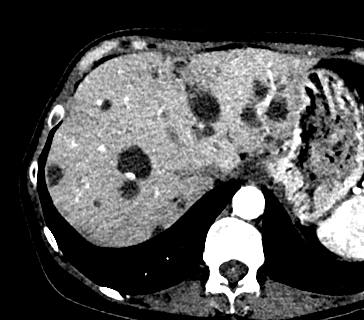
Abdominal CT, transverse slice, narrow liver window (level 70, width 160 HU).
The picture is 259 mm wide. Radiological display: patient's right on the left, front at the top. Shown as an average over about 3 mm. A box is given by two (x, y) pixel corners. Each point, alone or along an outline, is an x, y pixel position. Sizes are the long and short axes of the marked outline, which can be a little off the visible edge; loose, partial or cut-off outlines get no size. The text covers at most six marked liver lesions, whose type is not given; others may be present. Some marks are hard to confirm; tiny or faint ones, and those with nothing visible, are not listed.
Findings: This slice shows at least nine marked liver lesions. (1) Lobulated heterogeneous lesion in the left hepatic lobe, at (265, 110). (2) Lobulated hypoattenuating focal lesion in the right liver lobe, at (133, 161). It is larger on the slices below. (3) Lobulated hypoattenuating focal lesion mainly in the left lobe, at (204, 105). This slice passes near its upper end. (4) Hypoattenuating focal lesion, 16 x 13 mm, in the right lobe, within (46, 165)-(63, 186). (5) Hypoattenuating lesion in the left hepatic lobe, at (275, 140). (6) Hypoattenuating lesion, 8 mm, in the right lobe, toward the front, within (101, 100)-(110, 109). At this size, lesion 6 is too small to characterize. Lesion 1 is heterogeneous, ranging from about 5 to 135 HU. Its outline is notched, as when neighboring lesions touch. It is well defined.
Impression: Multiple liver lesions in both lobes.